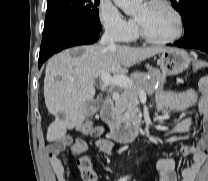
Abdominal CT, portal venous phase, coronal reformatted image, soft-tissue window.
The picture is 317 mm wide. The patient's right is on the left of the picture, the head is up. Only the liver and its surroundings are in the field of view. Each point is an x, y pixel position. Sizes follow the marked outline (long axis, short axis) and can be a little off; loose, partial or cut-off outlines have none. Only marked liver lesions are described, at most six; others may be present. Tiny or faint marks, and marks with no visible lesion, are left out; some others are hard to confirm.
- Findings: Three marked liver lesions are seen on this plane. (1) Hypoattenuating, poorly enhancing focal lesion, 26 x 19 mm, mostly in the right hepatic lobe, at (76, 51). (2) Round hypoattenuating, poorly enhancing lesion, 17 x 14 mm, in the right hepatic lobe, at (61, 116). (3) 13 x 10 mm poorly enhancing, hypoattenuating lesion in the right liver lobe, at (57, 77).
- Appearance: Lesion 1's attenuation is about 50 HU; the adjacent liver is about 95 HU.
- Impression: Multiple liver lesions in the right lobe, up to 2.6 cm here. All are hypoattenuating to the liver.